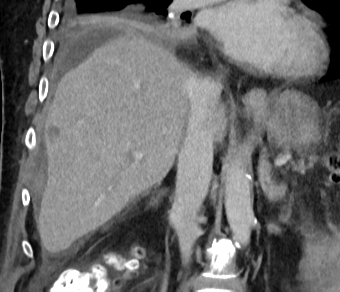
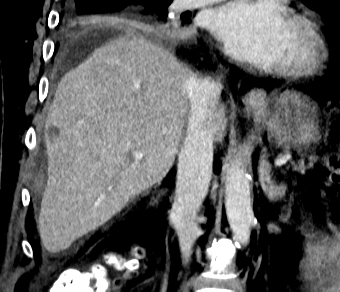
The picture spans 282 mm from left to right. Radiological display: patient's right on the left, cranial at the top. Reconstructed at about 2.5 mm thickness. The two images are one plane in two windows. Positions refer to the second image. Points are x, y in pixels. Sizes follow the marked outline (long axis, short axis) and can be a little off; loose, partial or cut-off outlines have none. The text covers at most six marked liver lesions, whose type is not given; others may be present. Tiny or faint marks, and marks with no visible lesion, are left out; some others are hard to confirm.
Portal venous liver CT, coronal reformatted image, soft-tissue window, then liver window.
Findings: A round hypoattenuating, poorly enhancing lesion is seen in the right hepatic lobe; it measures about 1.2 x 1.1 cm on this plane. It is hypoattenuating to the liver parenchyma by about 40 HU (50 versus 90 HU). Location on the image: (52, 132).
Conclusion: Round hypoattenuating, poorly enhancing lesion in the right hepatic lobe, 1.2 cm on this plane.